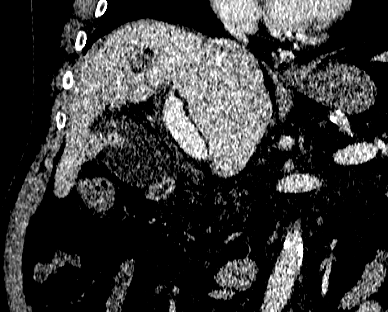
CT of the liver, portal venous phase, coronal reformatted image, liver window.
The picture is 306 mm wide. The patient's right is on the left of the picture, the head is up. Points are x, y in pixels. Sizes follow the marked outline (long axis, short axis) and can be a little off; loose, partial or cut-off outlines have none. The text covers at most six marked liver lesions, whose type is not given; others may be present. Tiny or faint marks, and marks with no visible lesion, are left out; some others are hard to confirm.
{"findings": "This plane shows a hypoattenuating lesion in the right lobe, about 22 by 19 mm.", "appearance": "It measures about 45 HU against about 90 HU in the liver around it. It is partially enhancing, ranging from about 0 to 85 HU.", "impression": "Hypoattenuating lesion, 2.2 cm, in the right lobe."}